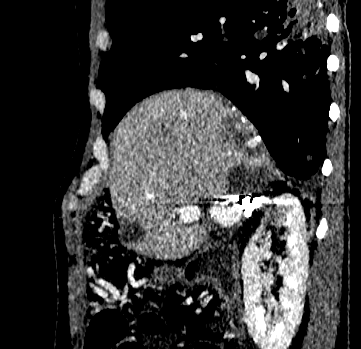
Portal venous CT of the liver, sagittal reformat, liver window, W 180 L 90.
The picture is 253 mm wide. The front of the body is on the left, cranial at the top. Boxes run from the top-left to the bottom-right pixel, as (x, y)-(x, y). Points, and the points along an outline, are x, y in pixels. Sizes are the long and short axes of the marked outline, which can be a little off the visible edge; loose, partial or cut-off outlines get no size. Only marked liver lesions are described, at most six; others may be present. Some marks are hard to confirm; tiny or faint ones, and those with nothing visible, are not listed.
Three focal liver lesions are marked on this plane. (1) Oval hypoattenuating, poorly enhancing lesion, 32 x 24 mm, in the right lobe, posteriorly, abutting the liver capsule, within (226, 163)-(269, 194). (2) Poorly enhancing, hypoattenuating lesion in the right lobe, posteriorly, at (231, 134). (3) Hypoattenuating lesion, 20 x 18 mm, in the liver, abutting the liver capsule, within (120, 220)-(145, 243). Lesion 1's attenuation is about 40 HU; the adjacent liver is about 95 HU.